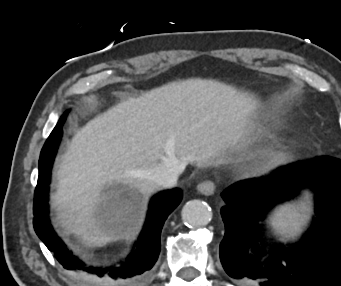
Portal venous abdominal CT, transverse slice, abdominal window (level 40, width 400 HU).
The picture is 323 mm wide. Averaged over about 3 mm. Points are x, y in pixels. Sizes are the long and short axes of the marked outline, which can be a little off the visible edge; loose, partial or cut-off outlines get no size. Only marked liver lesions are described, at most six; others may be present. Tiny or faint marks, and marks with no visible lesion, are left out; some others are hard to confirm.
On this image: This slice shows a hypoattenuating lesion in the right hepatic lobe, posteriorly, abutting the liver capsule, about 57 x 55 mm. Its attenuation is about 30 HU; the adjacent liver is about 90 HU.
Impression: Hypoattenuating lesion, 5.7 cm, in the right hepatic lobe.